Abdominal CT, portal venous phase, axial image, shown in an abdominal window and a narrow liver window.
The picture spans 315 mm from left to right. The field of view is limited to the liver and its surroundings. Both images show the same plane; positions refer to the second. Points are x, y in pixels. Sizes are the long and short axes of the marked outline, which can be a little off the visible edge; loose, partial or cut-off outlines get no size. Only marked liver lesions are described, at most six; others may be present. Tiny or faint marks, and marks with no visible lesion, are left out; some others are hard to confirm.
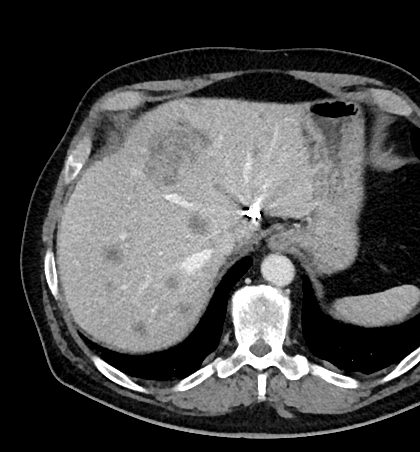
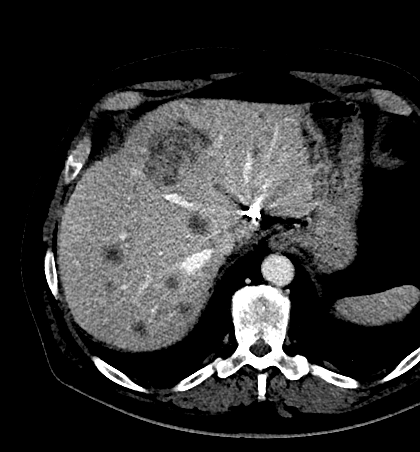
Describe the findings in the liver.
This slice shows seven marked liver lesions. (1) Hypoattenuating lesion in the liver, at (171, 145). (2) Round hypoattenuating focal lesion, 1.8 x 1.5 cm, in the right hepatic lobe, at (113, 255). (3) Rounded hypoattenuating lesion, 1.7 x 1.5 cm, in the liver, at (197, 224). (4) 1.3 x 1.1 cm hypoattenuating, poorly enhancing lesion in the right lobe, posteriorly, at (139, 328). (5) 1.2 x 0.9 cm hypoattenuating focal lesion in the right hepatic lobe, toward the back, at (183, 308). (6) 1.1 x 1.0 cm round hypoattenuating lesion in the right lobe, at (172, 282).
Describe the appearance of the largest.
Lesion 1's attenuation is about 75 HU; the adjacent liver is about 105 HU.